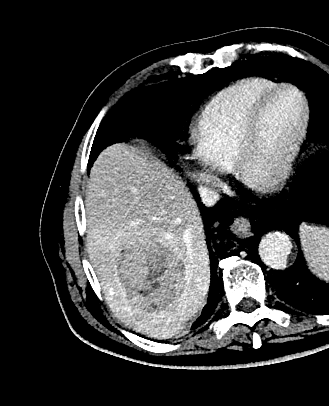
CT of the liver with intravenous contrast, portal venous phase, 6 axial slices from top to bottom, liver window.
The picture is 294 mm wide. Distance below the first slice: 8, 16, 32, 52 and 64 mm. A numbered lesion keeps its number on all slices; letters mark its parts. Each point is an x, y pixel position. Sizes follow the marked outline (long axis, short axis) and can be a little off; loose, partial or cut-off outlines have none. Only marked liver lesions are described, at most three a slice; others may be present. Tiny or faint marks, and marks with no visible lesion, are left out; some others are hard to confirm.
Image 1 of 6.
(1) This slice shows a hypoattenuating mass in the right hepatic lobe, about 71 x 58 mm. It is hypoattenuating to the liver parenchyma by about 20 HU (75 versus 95 HU).
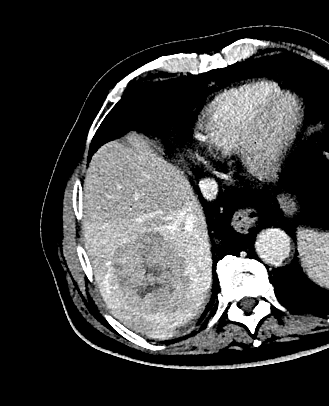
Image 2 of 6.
(1) Large hypoattenuating lesion in the right hepatic lobe. It measures about 75 HU against about 95 HU in the liver around it. Location on the image: (150, 267).
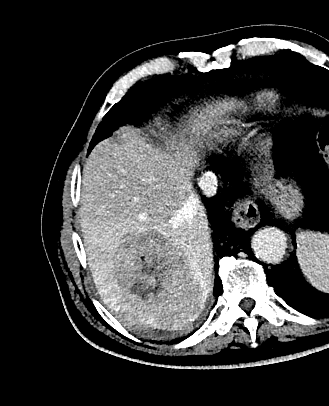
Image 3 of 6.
(1) This slice shows an oval slightly hypoattenuating lesion in the right hepatic lobe, about 91 x 64 mm. It is hypoattenuating to the liver parenchyma by about 15 HU (75 versus 90 HU).
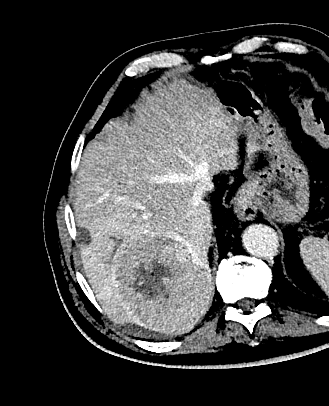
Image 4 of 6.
This slice shows two marked liver lesions. (1) Oval mildly hypoattenuating mass lesion, 94 x 72 mm, in the right hepatic lobe, at (165, 290). (2) Poorly enhancing, hypoattenuating lesion, 16 x 14 mm, in the right lobe, at (83, 237). Lesion 1 measures about 80 HU against about 90 HU in the liver around it.
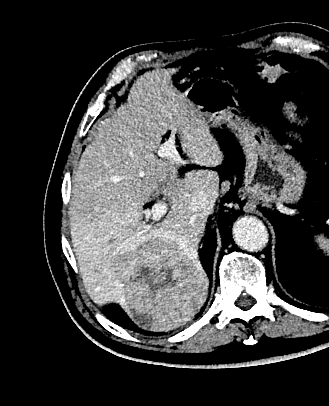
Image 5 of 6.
(1) There is a hypoattenuating lesion in the right liver lobe, subcapsular, measuring about 90 x 81 mm. Its attenuation is about 75 HU; the adjacent liver is about 100 HU.
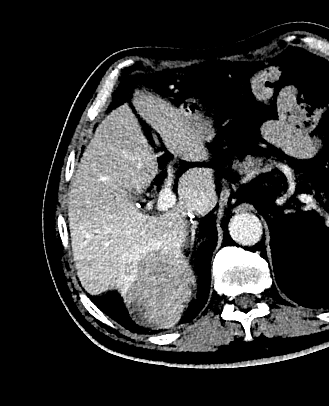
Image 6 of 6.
(1) Hypoattenuating lesion in the right hepatic lobe, subcapsular, about 70 x 56 mm. It is hypoattenuating to the liver parenchyma by about 25 HU (75 versus 100 HU).
Conclusion: The scan holds two marked liver lesions in the right lobe.